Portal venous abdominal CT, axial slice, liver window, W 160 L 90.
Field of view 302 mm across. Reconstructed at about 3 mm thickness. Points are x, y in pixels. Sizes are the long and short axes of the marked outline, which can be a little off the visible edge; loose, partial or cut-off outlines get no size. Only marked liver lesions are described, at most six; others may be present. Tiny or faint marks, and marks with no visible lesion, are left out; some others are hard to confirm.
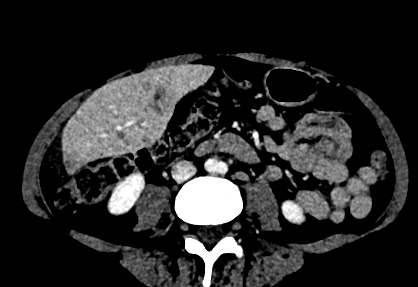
{"findings": "At least two marked liver lesions are seen on this slice. (1) Hypoattenuating focal lesion, in the liver, at (162, 101). (2) 4 mm hypoattenuating focal lesion in the right liver lobe, at (120, 135). At this size, lesion 2 is too small to characterize.", "appearance": "Lesion 1's attenuation is about 80 HU; the adjacent liver is about 105 HU.", "impression": "Multiple liver lesions."}